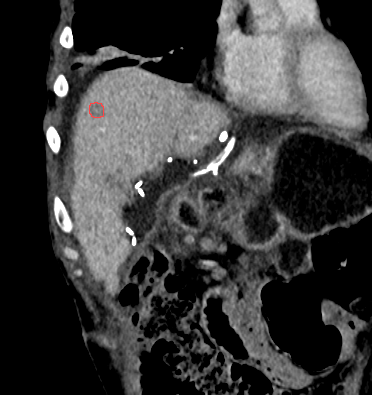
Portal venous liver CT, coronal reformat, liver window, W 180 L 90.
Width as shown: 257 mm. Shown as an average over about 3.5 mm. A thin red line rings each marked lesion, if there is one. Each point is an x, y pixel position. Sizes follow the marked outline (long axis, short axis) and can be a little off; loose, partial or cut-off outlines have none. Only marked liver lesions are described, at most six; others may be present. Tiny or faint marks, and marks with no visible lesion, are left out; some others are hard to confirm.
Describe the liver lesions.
Rounded slightly hypoattenuating focal lesion in the right hepatic lobe, about 11 x 9 mm.
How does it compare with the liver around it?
It measures about 90 HU against about 105 HU in the liver around it.